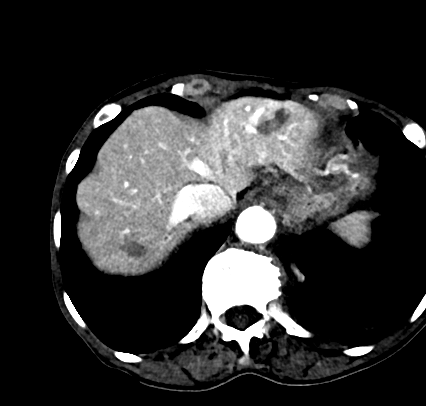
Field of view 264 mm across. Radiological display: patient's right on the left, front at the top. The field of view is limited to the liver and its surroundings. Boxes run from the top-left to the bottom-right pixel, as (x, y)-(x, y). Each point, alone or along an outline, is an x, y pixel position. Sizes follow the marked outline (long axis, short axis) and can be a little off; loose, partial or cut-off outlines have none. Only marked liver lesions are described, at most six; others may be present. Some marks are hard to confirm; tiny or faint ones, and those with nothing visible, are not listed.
CT of the liver, axial image, liver window, W 150 L 100.
Two marked liver lesions are seen on this slice. (1) Oval hypoattenuating lesion, 21 by 11 mm, in the left lobe, within (257, 109)-(286, 134). (2) Ovoid hypoattenuating lesion, in the right lobe, posteriorly, at (135, 249). It is larger on the slices below. Lesion 1 is hypoattenuating to the liver parenchyma by about 50 HU (85 versus 135 HU).